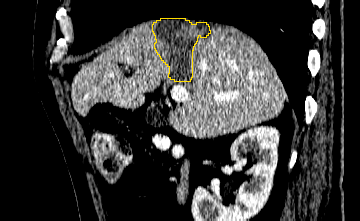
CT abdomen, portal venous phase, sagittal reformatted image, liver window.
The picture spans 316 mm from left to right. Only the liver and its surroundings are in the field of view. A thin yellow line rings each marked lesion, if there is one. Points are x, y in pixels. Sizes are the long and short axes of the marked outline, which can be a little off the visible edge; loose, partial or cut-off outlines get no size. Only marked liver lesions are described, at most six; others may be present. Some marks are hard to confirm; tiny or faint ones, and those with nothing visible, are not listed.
There is a poorly enhancing, hypoattenuating lesion in the right liver lobe, abutting the liver capsule, measuring about 5.9 x 5.0 cm overall. It measures about 45 HU against about 85 HU in the liver around it. It may consist of adjoining lesions.